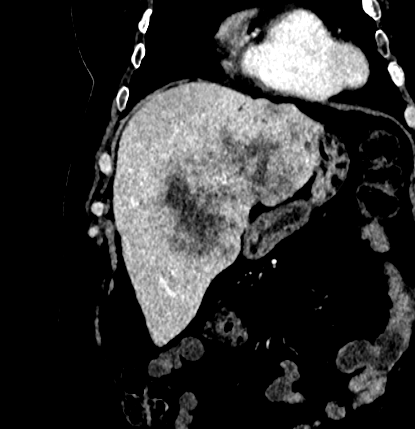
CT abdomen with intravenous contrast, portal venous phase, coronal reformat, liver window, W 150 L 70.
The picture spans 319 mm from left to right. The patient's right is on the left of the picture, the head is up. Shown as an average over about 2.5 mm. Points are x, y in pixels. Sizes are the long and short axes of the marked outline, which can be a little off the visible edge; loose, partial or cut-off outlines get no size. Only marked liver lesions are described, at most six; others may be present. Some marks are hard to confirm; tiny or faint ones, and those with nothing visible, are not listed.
Two marked liver lesions are seen on this plane. (1) Large hypoattenuating lesion in the left hepatic lobe, at (192, 215). (2) Ovoid hypoattenuating lesion, 11 by 6 mm, in the left liver lobe, at (275, 110). Lesion 1's attenuation is about 60 HU; the adjacent liver is about 100 HU. It enhances only in part, measuring from about 25 to 90 HU. Its outline is notched, as when neighboring lesions touch.